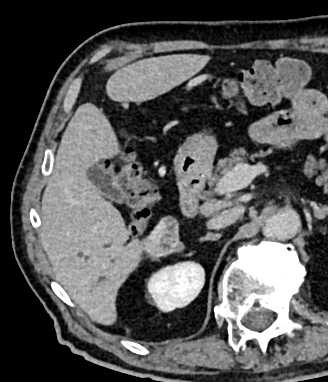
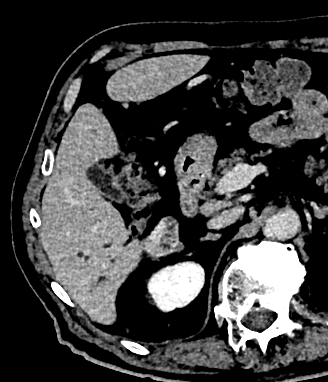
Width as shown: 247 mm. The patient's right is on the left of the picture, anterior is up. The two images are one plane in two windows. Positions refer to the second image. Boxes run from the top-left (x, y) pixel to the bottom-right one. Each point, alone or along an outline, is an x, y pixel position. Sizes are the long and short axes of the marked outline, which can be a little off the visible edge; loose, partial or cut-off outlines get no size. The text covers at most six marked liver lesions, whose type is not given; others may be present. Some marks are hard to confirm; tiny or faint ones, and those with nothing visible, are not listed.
CT abdomen, portal venous phase, axial slice, shown in an abdominal window and a narrow liver window.
FINDINGS: There is a hypoattenuating focal lesion in the right liver lobe, subcapsular. It is larger on the slices above. It is hypoattenuating to the liver parenchyma by about 25 HU (75 versus 100 HU). It lies at (168, 241).
Summary: Hypoattenuating focal lesion in the right liver lobe on this slice.